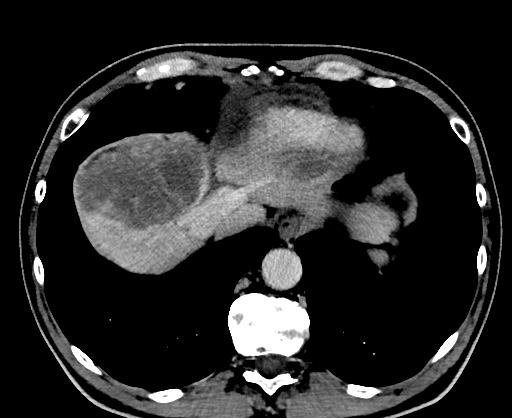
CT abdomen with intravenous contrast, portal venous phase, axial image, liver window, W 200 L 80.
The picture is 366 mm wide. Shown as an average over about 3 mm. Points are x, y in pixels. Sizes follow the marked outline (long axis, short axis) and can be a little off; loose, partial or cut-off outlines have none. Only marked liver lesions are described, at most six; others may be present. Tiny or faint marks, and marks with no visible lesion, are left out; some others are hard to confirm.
This slice shows an ovoid hypoattenuating, poorly enhancing mass mostly in the right hepatic lobe, about 93 x 65 mm. It is hypoattenuating to the liver parenchyma by about 50 HU (50 versus 100 HU).